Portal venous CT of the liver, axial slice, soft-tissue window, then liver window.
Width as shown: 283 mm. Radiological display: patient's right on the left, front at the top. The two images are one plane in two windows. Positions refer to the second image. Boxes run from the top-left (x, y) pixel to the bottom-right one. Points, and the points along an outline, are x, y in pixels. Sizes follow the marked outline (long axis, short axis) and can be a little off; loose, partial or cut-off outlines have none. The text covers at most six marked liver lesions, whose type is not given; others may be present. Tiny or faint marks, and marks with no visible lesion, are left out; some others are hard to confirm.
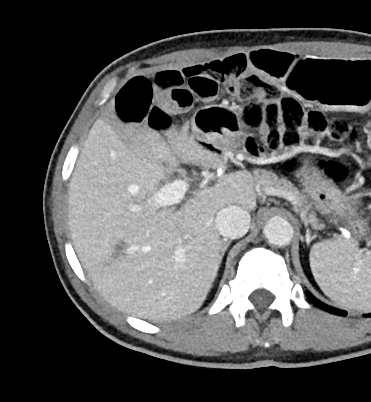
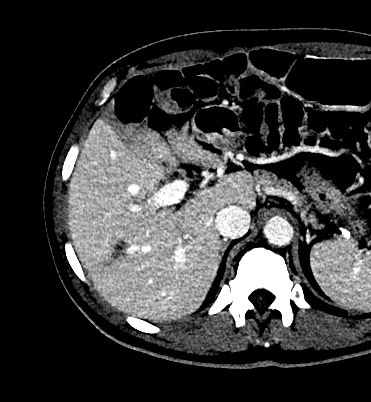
Description: Ovoid hypoattenuating focal lesion in the right lobe, about 1.5 x 1.0 cm. It measures about 70 HU against about 120 HU in the liver around it. Position: (112, 241) to (127, 259).
Summary: Ovoid hypoattenuating focal lesion, 1.5 cm, in the right lobe.